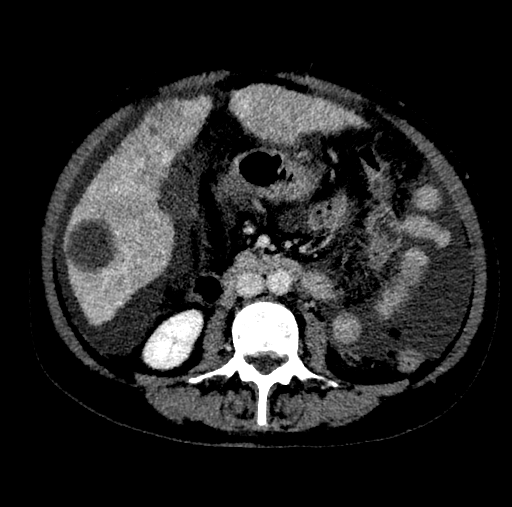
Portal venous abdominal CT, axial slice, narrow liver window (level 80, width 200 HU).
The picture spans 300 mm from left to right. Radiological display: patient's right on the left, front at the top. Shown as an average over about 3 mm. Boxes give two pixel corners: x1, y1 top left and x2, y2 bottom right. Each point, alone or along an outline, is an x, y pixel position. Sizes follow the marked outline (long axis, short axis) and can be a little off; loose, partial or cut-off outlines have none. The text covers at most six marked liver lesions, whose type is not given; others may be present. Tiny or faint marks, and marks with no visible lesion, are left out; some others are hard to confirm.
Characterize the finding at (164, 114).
Mildly hypoattenuating lesion in the liver. It measures about 80 HU against about 95 HU in the liver around it.
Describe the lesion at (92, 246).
Rounded hypoattenuating lesion in the right hepatic lobe, about 3.2 x 3.1 cm. It measures about 30 HU against about 100 HU in the liver around it.